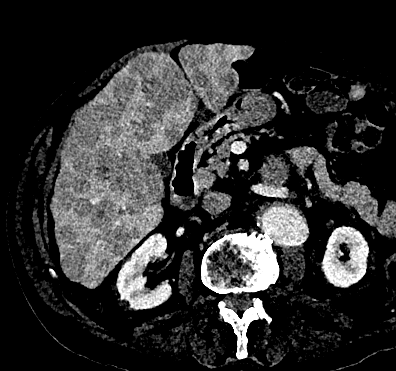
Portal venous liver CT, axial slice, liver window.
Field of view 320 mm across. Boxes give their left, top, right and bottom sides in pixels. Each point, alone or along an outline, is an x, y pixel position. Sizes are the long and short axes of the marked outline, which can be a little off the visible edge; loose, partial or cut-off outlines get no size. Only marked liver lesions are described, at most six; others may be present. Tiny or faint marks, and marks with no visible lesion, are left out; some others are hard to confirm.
One marked liver lesion appears as at least six separate parts on this slice. (1a) Large hypoattenuating part, mainly in the right lobe, at (123, 170). (1b) Lobulated hypoattenuating part in the right liver lobe, toward the back, at (75, 261). (1c) Hypoattenuating part, in the left lobe, abutting the liver capsule, at (215, 92). (1d) Mildly hypoattenuating part in the left lobe, abutting the liver capsule, at (195, 57). (1e) 15 x 12 mm rounded hypoattenuating part in the liver, subcapsular, within left=166, top=126, right=180, bottom=143. (1f) Rounded hypoattenuating part, 10 x 9 mm, in the left liver lobe, abutting the liver capsule, within left=214, top=45, right=224, bottom=55. Part 1a measures about 75 HU against about 95 HU in the liver around it. It could be a cluster of lesions or two adjacent lesions that have merged.